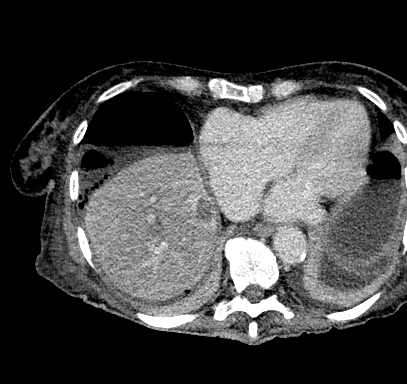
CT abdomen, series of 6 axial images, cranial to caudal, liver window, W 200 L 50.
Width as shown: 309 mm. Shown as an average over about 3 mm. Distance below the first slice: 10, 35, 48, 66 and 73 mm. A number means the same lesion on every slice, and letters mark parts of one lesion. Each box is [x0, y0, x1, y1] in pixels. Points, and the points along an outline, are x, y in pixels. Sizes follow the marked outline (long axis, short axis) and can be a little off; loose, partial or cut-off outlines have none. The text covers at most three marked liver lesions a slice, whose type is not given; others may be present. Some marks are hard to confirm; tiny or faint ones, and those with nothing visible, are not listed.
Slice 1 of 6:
(1) This slice shows a hypoattenuating lesion in the liver, about 17 x 15 mm. It measures about 45 HU against about 70 HU in the liver around it. It lies within [196, 199, 214, 220].
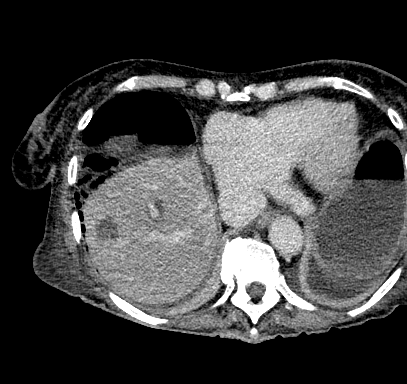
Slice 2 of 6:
(2) There is a round hypoattenuating lesion in the right liver lobe, measuring about 19 x 19 mm. It is hypoattenuating to the liver parenchyma by about 40 HU (30 versus 70 HU). It lies within [95, 216, 117, 240].
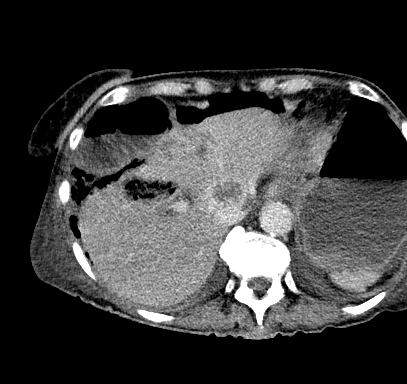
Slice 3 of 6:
There are three marked areas on this slice; they are parts of two liver lesions. (3) Oval hypoattenuating focal lesion, 21 x 14 mm, in the liver, within [214, 181, 241, 200]. (4a) Hypoattenuating part in the liver, at (166, 146). This slice passes near its upper end. (4b) Hypoattenuating part in the liver, at (201, 149). It is larger on the slices below. Lesion 3 measures about 45 HU against about 80 HU in the liver around it.
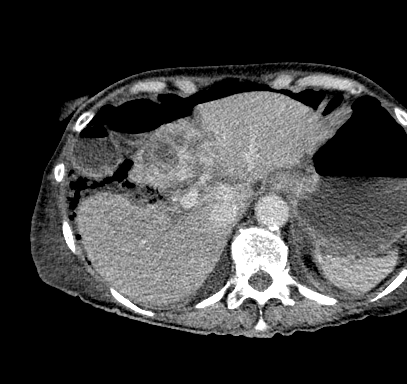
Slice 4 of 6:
Two focal liver lesions are marked on this slice. (4) Hypoattenuating lesion mostly in the right hepatic lobe, at (163, 151). (5) Hypoattenuating lesion, in the liver, at (195, 123). Lesion 4 measures about 45 HU against about 70 HU in the liver around it.
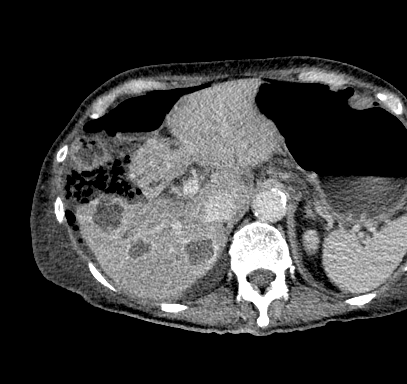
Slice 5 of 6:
Four marked liver lesions are seen on this slice. (6) Rounded hypoattenuating lesion, 24 x 22 mm, in the right hepatic lobe, within [93, 199, 122, 230]. (7) 22 x 20 mm round hypoattenuating lesion mostly in the right hepatic lobe, within [186, 238, 213, 263]. (8) Hypoattenuating focal lesion, 16 x 12 mm, in the right lobe, within [129, 240, 149, 257]. Lesion 6 measures about 25 HU against about 70 HU in the liver around it.
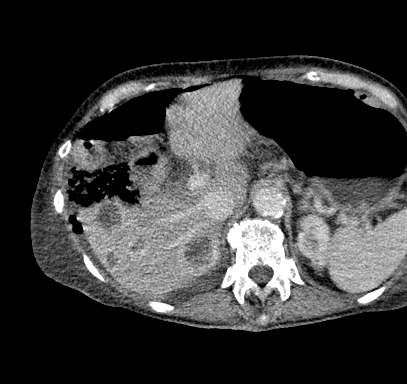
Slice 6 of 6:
Four marked liver lesions are seen on this slice. (7) 24 x 23 mm rounded hypoattenuating focal lesion mostly in the right hepatic lobe, within [185, 236, 212, 265]. (6) Round hypoattenuating focal lesion, 20 x 18 mm, in the right hepatic lobe, within [97, 204, 120, 228]. (9) 10 x 7 mm ovoid hypoattenuating lesion in the right liver lobe, within [107, 253, 116, 265]. Lesion 7 is hypoattenuating to the liver parenchyma by about 35 HU (35 versus 70 HU).
Impression: Ten marked liver lesions are seen on these slices.